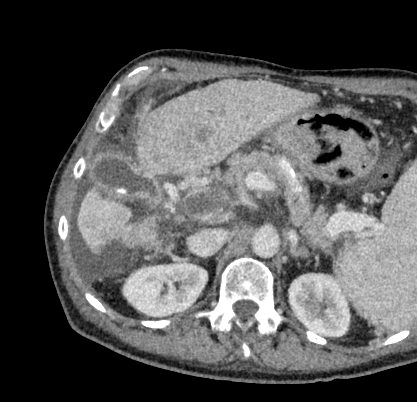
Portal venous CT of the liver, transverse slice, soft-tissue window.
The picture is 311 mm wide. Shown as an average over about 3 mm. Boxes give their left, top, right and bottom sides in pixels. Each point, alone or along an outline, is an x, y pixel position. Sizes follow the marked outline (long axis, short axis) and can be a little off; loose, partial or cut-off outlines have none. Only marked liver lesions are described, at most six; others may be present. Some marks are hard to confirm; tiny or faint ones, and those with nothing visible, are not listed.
{"findings": "A hypoattenuating lesion is seen in the liver.", "appearance": "It measures about 90 HU against about 110 HU in the liver around it.", "position": "It lies at (188, 140).", "impression": "Hypoattenuating lesion in the liver."}